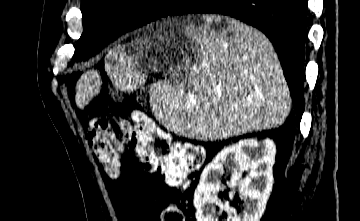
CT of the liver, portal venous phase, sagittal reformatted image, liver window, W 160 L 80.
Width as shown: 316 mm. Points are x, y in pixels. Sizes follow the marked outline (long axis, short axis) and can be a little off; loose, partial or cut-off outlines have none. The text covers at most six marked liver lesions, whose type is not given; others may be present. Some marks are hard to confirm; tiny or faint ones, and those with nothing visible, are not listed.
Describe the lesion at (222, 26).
Poorly enhancing, hypoattenuating lesion in the right hepatic lobe, about 23 by 14 mm. It measures about 40 HU against about 90 HU in the liver around it.
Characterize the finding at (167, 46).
Large poorly enhancing, hypoattenuating lesion in the right lobe. It measures about 45 HU against about 90 HU in the liver around it.